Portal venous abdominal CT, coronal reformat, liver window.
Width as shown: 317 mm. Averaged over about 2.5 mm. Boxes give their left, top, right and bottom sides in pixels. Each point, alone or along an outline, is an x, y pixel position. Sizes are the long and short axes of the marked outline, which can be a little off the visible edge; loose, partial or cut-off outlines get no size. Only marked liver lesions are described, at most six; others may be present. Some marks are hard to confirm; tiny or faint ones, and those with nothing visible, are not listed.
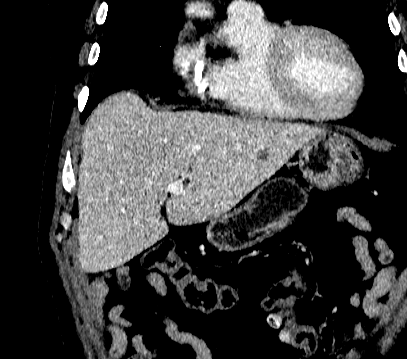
On this image: Round hypoattenuating, poorly enhancing lesion in the left lobe, about 10 by 9 mm. Its attenuation is about 50 HU; the adjacent liver is about 95 HU. Its edge follows (259, 150) (267, 151) (268, 156) (265, 161) (257, 157) (257, 153).
IMPRESSION: Round hypoattenuating, poorly enhancing lesion in the left lobe, up to 1.0 cm here.